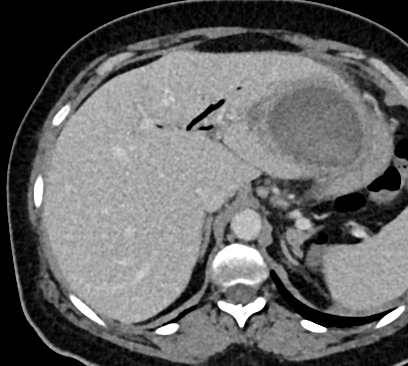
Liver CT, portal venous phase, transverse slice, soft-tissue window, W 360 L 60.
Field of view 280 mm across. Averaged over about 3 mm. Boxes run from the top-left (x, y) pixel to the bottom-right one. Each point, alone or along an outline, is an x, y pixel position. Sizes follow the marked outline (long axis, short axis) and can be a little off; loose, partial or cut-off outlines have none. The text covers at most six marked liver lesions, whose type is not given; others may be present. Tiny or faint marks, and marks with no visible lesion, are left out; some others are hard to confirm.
Findings: Large hypoattenuating, poorly enhancing lesion mostly in the left hepatic lobe. It is hypoattenuating to the liver parenchyma by about 65 HU (45 versus 110 HU). It lies at (311, 120).
Conclusion: Large hypoattenuating, poorly enhancing lesion mostly in the left hepatic lobe on this slice.